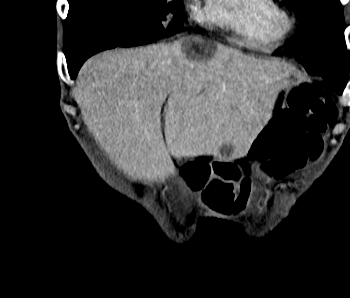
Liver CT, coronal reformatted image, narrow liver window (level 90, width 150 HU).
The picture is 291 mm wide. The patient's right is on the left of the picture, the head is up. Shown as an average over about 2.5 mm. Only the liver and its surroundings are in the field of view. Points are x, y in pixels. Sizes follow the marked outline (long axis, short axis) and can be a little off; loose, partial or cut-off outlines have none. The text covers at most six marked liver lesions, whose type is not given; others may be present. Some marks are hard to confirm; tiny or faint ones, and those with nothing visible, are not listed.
Three marked liver lesions are seen on this plane. (1) Oval hypoattenuating lesion, 31 by 24 mm, in the left hepatic lobe, at (201, 49). (2) 13 by 12 mm rounded hypoattenuating lesion in the left hepatic lobe, at (226, 150). (3) Hypoattenuating focal lesion, in the left hepatic lobe, at (292, 78). This plane passes near its edge. Lesion 1 measures about 60 HU against about 100 HU in the liver around it.